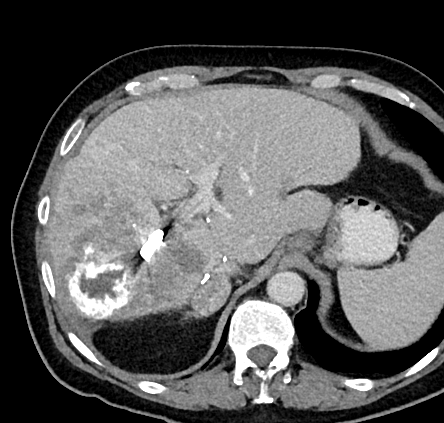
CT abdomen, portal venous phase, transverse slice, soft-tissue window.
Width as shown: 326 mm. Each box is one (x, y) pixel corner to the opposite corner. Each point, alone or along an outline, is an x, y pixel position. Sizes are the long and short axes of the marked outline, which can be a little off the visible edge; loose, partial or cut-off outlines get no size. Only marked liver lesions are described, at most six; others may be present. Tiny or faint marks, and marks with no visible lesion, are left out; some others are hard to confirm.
On this image: Large lesion mostly in the right hepatic lobe, abutting the liver capsule. Position: (122, 275).
Conclusion: Large lesion mostly in the right hepatic lobe.